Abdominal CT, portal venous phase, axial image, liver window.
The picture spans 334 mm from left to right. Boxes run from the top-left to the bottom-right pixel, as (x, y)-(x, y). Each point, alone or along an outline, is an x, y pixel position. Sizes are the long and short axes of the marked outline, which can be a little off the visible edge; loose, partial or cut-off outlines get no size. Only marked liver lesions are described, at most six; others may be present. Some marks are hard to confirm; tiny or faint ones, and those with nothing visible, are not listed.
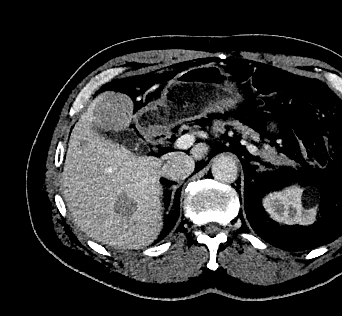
Description: At least two marked liver lesions are seen on this slice. (1) 38 x 33 mm rounded lesion in the right lobe, abutting the liver capsule, outline (112, 94) (122, 94) (124, 95) (129, 100) (131, 104) (131, 112) (129, 116) (126, 121) (118, 127) (110, 127) (107, 125) (104, 125) (100, 123) (94, 116) (94, 106) (96, 102) (99, 99) (103, 97) (107, 97). (2) 27 x 23 mm hypoattenuating lesion in the right hepatic lobe, outline (123, 192) (129, 197) (132, 198) (136, 203) (136, 209) (128, 219) (120, 217) (114, 210) (114, 205) (117, 196).
Summary: Multiple liver lesions in the right lobe, up to 3.8 cm here.